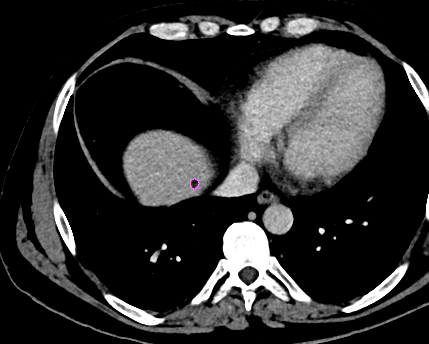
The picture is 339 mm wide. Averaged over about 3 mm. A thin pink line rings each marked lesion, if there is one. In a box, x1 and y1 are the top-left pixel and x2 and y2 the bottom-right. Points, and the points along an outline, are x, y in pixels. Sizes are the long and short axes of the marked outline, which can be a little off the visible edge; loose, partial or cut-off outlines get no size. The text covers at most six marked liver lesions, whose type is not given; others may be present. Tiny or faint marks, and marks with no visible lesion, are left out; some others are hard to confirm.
Abdominal CT, axial slice, narrow liver window (level 80, width 200 HU).
FINDINGS: Hypoattenuating lesion in the liver, about 7 mm. At this size it is too small to characterize.
Summary: Hypoattenuating lesion, 7 mm, in the liver.